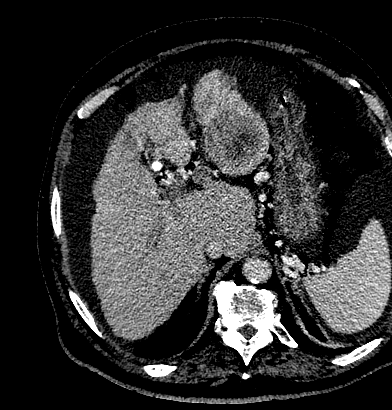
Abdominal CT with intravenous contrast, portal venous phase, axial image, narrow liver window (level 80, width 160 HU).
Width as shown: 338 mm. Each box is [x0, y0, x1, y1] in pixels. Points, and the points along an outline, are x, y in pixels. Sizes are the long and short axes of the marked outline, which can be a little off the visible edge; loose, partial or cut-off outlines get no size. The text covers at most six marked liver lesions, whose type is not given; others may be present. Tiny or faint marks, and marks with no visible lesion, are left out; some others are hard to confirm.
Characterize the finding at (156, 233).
Faintly hypoattenuating focal lesion in the right hepatic lobe. It measures about 70 HU against about 85 HU in the liver around it.
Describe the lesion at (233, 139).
Hypoattenuating mass in the left hepatic lobe, about 51 x 49 mm. It is hypoattenuating to the liver parenchyma by about 20 HU (65 versus 85 HU).